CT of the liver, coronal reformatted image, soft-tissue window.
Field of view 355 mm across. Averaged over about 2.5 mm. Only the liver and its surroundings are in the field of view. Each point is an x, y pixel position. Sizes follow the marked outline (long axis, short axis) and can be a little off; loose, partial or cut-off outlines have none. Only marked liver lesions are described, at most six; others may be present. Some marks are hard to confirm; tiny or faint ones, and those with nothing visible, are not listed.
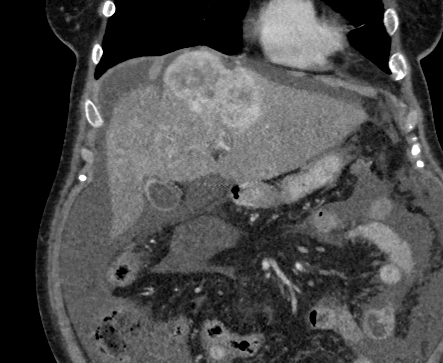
FINDINGS: A large hyperattenuating mass is seen mostly in the left hepatic lobe. It measures about 95 HU against about 70 HU in the liver around it. It is heterogeneous, ranging from about 55 to 125 HU. Its outline is notched, as when neighboring lesions touch. It lies at (207, 86).
Summary: Large hyperattenuating mass mostly in the left hepatic lobe on this plane.